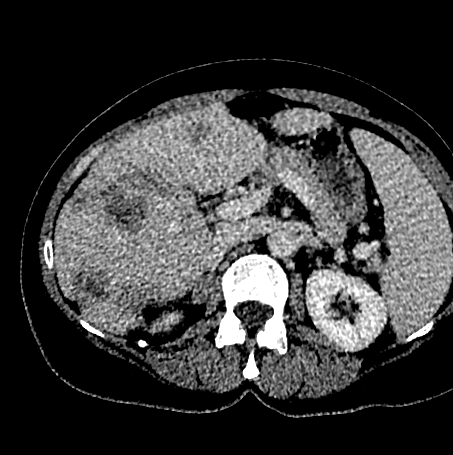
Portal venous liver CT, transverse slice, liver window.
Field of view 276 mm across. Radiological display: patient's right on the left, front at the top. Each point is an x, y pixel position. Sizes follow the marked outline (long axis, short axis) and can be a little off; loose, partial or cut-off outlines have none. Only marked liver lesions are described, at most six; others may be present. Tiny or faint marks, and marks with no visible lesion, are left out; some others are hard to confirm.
This slice shows four marked areas, which belong to two liver lesions. (1a) Hypoattenuating part, in the right liver lobe, at (88, 286). (1b) Hypoattenuating part, in the right hepatic lobe, at (128, 213). (2) Round hypoattenuating lesion, 13 by 11 mm, in the liver, at (199, 130). (1c) Hypoattenuating part in the right hepatic lobe, at (143, 178). Part 1a measures about 60 HU against about 90 HU in the liver around it. It is partially enhancing, ranging from about 25 to 90 HU. It may consist of adjoining lesions.